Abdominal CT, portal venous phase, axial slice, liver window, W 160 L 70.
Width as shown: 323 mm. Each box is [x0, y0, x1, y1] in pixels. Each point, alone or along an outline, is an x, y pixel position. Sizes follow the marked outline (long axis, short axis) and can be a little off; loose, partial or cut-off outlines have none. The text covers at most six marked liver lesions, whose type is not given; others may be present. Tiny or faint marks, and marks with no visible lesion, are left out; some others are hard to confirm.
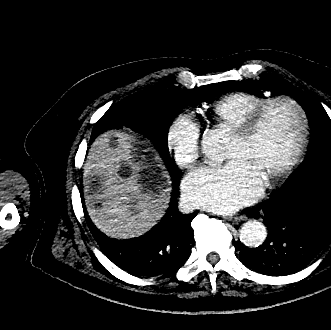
Findings: This slice shows five marked liver lesions. (1) 60 by 42 mm hypoattenuating lesion mostly in the right hepatic lobe, outline 137,138 141,138 146,141 154,150 166,180 166,187 160,194 156,196 151,196 145,193 142,193 139,190 137,183 132,175 125,178 120,176 118,173 119,167 122,163 129,163 130,162 131,144. (2) 23 by 22 mm round poorly enhancing, hypoattenuating lesion in the right liver lobe, outline 90,172 100,174 105,179 104,188 99,193 89,194 85,188 85,177. (3) 12 by 11 mm hypoattenuating lesion in the right lobe, outline 111,136 114,136 117,138 118,144 115,147 111,147 108,145 108,139. (4) Hypoattenuating lesion, in the right lobe, at (132, 204). It is larger on the slices above. (5) 8 mm hypoattenuating lesion in the right lobe, outline 96,201 101,204 99,207 94,207 93,204. Lesion 5 is too small to characterize. Lesion 1 measures about 25 HU against about 75 HU in the liver around it.
Summary: Five liver lesions in the right lobe, the largest 6.0 cm on this slice. All are hypoattenuating to the liver.